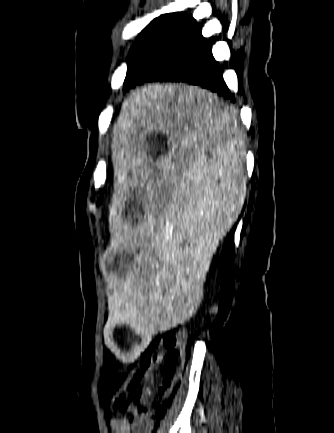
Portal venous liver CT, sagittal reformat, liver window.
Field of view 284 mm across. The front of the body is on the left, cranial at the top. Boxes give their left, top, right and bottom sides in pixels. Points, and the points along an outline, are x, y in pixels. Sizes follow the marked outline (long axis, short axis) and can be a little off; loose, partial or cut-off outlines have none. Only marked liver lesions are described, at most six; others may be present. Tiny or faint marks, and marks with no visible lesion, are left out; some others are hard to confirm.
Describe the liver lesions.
This plane shows at least five marked liver lesions. (1) Hypoattenuating lesion, in the right liver lobe, toward the front, subcapsular, at (126, 336). (2) Ovoid hypoattenuating lesion, 35 by 20 mm, in the right lobe, within left=121, top=187, right=150, bottom=224. (3) Round hypoattenuating lesion, 28 by 25 mm, in the right hepatic lobe, toward the front, within left=105, top=250, right=133, bottom=277. (4) Hypoattenuating, poorly enhancing lesion, 27 by 22 mm, in the right liver lobe, within left=144, top=130, right=168, bottom=158. (5) Mildly hypoattenuating lesion in the right liver lobe, at (166, 190).
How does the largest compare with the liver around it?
Lesion 1 measures about 80 HU against about 105 HU in the liver around it. It is partially enhancing, ranging from about 15 to 120 HU. It could be a cluster of lesions or two adjacent lesions that have merged.